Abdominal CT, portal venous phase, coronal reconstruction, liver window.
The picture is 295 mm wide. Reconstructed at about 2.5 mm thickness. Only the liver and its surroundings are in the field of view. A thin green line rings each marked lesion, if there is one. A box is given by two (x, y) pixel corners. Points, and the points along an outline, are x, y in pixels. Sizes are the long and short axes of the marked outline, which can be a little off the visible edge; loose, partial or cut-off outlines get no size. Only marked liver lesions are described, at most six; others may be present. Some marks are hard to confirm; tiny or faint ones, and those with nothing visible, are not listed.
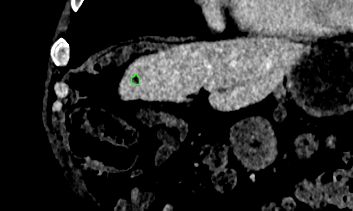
- Findings: A hypoattenuating lesion is seen in the liver; it measures about 7 mm on this plane. At this size it is too small to characterize.
- Impression: Hypoattenuating lesion in the liver, up to 7 mm here.